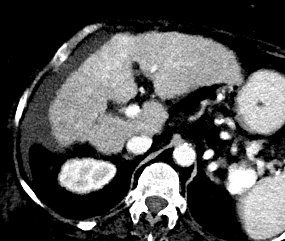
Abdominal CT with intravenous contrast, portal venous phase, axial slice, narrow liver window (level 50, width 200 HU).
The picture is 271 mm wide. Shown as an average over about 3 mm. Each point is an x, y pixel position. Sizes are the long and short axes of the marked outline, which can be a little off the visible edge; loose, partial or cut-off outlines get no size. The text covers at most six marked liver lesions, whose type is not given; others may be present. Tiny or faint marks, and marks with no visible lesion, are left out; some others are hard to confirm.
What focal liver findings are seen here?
This slice shows a slightly hyperattenuating mass lesion in the liver. It is larger on the slices above.
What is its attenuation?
It measures about 100 HU against about 90 HU in the liver around it.
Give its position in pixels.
It lies at (112, 54).